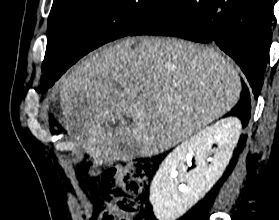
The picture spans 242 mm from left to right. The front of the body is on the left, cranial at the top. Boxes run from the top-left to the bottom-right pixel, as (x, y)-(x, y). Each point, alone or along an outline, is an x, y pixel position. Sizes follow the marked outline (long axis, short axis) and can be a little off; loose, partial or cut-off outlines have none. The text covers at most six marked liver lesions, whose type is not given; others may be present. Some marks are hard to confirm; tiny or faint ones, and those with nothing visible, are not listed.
CT of the liver, sagittal reformat, liver window, W 200 L 70.
Description: There are at least three marked areas on this plane; they are parts of at least two liver lesions. (1a) Hypoattenuating part in the right hepatic lobe, at (121, 129). (1b) Mildly hypoattenuating part mainly in the right lobe, at (84, 109). (2) Hypoattenuating lesion, 0.4 cm, in the right liver lobe, outline (133, 44) (135, 44) (135, 47) (133, 49) (131, 46). Lesion 2 is too small to characterize. Part 1a is hypoattenuating to the liver parenchyma by about 20 HU (65 versus 85 HU).
Summary: Multiple liver lesions in the right lobe. All are hypoattenuating to the liver.